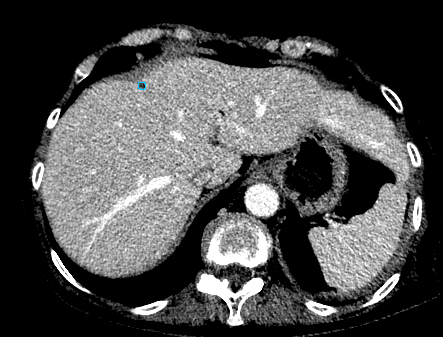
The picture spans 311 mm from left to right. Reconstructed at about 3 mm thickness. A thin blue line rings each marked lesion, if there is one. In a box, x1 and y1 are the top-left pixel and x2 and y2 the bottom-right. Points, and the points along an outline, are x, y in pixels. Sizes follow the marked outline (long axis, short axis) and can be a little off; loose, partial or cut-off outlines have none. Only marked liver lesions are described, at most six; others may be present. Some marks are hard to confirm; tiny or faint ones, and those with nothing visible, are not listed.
CT of the liver, portal venous phase, transverse slice, liver window, W 160 L 90.
Hypoattenuating lesion in the liver, about 0.5 cm. At this size it is too small to characterize.